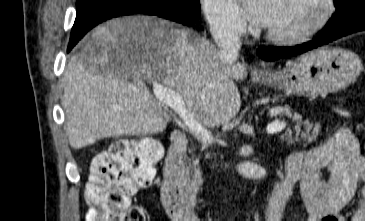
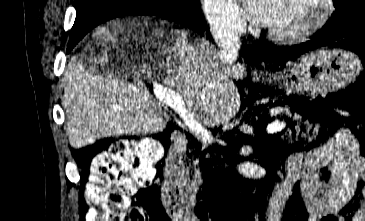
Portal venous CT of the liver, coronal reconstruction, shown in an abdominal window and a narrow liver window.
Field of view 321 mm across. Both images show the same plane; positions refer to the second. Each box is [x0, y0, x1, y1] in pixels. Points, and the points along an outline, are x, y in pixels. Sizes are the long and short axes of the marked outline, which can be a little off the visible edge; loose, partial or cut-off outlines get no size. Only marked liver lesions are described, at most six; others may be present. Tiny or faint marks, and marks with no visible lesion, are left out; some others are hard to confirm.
Two marked liver lesions are seen on this plane. (1) 9.1 x 6.0 cm poorly enhancing, hypoattenuating lesion in the right hepatic lobe, subcapsular, within [76, 15, 179, 82]. (2) Hypoattenuating focal lesion, 1.4 x 1.2 cm, in the liver, subcapsular, within [186, 31, 201, 45]. Lesion 1 is hypoattenuating to the liver parenchyma by about 50 HU (45 versus 95 HU).